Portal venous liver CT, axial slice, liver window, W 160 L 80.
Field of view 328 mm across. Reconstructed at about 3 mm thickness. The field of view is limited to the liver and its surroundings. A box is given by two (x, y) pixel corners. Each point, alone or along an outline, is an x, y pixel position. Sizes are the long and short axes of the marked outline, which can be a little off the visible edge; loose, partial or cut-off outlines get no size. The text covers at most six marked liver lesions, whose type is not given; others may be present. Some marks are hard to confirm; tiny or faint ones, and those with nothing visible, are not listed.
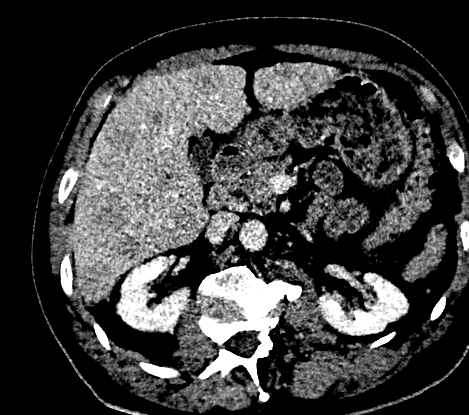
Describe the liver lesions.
At least six marked liver lesions are seen on this slice. (1) Lobulated slightly hypoattenuating lesion, in the right liver lobe, at (110, 214). (2) Hypoattenuating lesion, in the right hepatic lobe, at (95, 280). (3) Slightly hypoattenuating lesion, in the left lobe, at (206, 83). (4) Slightly hypoattenuating lesion, 2.0 x 1.6 cm, mostly in the right hepatic lobe, outline (116, 128) (125, 128) (134, 134) (135, 141) (127, 149) (117, 148) (109, 141) (108, 137). (5) Hypoattenuating lesion, in the liver, at (164, 180). (6) Hypoattenuating focal lesion, 0.9 cm, in the liver, outline (154, 112) (159, 112) (161, 114) (159, 123) (154, 123) (150, 119) (149, 116).
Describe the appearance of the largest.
Lesion 1 is hypoattenuating to the liver parenchyma by about 15 HU (85 versus 100 HU). It may consist of adjoining lesions.